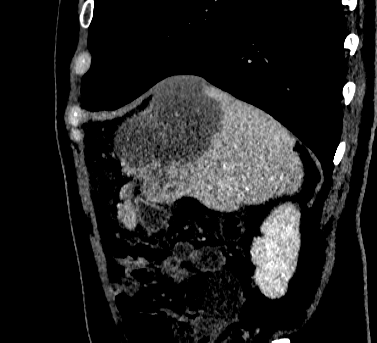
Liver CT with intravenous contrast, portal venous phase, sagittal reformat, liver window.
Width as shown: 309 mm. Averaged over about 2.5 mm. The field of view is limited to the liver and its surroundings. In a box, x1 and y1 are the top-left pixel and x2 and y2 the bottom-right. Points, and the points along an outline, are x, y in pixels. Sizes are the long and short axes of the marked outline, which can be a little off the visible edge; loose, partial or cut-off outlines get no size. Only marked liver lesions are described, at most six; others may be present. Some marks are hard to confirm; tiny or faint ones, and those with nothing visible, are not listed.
Description: Large hypoattenuating, poorly enhancing lesion in the right lobe, abutting the liver capsule. It measures about 50 HU against about 100 HU in the liver around it. It lies at (177, 130).
Impression: Large hypoattenuating, poorly enhancing lesion in the right lobe on this plane.